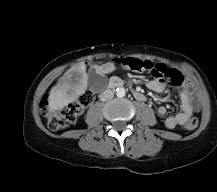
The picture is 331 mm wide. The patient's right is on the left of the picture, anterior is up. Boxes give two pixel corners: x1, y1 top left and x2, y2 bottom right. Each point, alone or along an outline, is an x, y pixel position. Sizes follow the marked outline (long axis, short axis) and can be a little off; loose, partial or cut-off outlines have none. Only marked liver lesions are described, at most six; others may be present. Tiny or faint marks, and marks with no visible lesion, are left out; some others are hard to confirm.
Portal venous CT of the liver, axial slice, soft-tissue window, W 360 L 60.
Findings: A poorly enhancing, hypoattenuating lesion is seen in the right lobe. It is larger on the slices above. It measures about 60 HU against about 95 HU in the liver around it. Location on the image: (73, 78).
Summary: Poorly enhancing, hypoattenuating lesion in the right lobe.